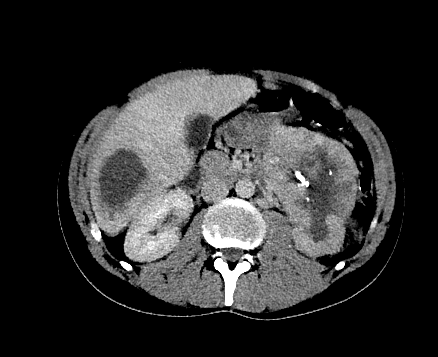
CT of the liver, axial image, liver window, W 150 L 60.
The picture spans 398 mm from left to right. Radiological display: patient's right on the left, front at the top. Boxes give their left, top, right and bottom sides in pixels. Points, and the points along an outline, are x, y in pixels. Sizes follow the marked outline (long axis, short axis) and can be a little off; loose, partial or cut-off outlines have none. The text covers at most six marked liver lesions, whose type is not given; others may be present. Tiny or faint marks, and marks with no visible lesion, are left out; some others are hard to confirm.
Findings: A hypoattenuating mass is seen in the right liver lobe; it measures about 6.5 x 4.4 cm on this slice. It measures about 30 HU against about 75 HU in the liver around it. Its outline runs through (119, 149) (126, 149) (134, 152) (138, 156) (142, 165) (145, 168) (147, 177) (142, 191) (129, 202) (127, 207) (123, 211) (116, 213) (112, 218) (110, 218) (100, 208) (96, 189) (98, 184) (99, 171) (103, 160).
Summary: Hypoattenuating mass in the right liver lobe, up to 6.5 cm here.